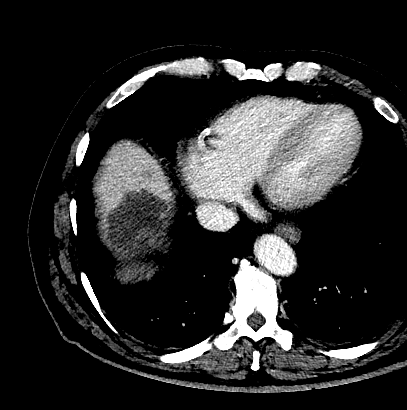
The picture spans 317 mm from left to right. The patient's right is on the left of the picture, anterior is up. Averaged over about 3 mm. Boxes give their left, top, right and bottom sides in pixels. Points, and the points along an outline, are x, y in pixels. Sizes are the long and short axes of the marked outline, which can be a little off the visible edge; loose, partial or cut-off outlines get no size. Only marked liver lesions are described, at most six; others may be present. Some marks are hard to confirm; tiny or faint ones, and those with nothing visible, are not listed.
CT abdomen, portal venous phase, axial image, liver window.
- Findings: A large hypoattenuating mass lesion is seen in the right hepatic lobe, subcapsular.
- Appearance: It measures about 25 HU against about 95 HU in the liver around it. Its attenuation is heterogeneous.
- Position: (142, 222).
- Impression: Large hypoattenuating mass lesion in the right hepatic lobe on this slice.